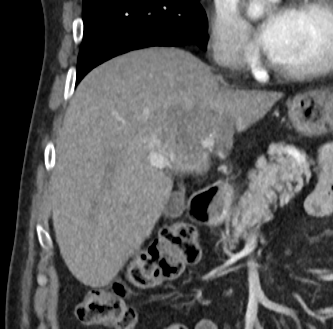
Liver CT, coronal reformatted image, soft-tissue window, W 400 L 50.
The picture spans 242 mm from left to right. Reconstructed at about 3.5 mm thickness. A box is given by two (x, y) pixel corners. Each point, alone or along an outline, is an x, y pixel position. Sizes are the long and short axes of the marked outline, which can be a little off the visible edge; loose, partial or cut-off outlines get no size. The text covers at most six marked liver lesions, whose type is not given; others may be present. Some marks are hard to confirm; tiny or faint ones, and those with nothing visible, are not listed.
Description: A hypoattenuating lesion is seen in the liver; it measures about 56 by 39 mm on this plane. It measures about 50 HU against about 75 HU in the liver around it. Its bounding box is (158, 103)-(230, 156).
Impression: Hypoattenuating lesion in the liver, 5.6 cm on this plane.